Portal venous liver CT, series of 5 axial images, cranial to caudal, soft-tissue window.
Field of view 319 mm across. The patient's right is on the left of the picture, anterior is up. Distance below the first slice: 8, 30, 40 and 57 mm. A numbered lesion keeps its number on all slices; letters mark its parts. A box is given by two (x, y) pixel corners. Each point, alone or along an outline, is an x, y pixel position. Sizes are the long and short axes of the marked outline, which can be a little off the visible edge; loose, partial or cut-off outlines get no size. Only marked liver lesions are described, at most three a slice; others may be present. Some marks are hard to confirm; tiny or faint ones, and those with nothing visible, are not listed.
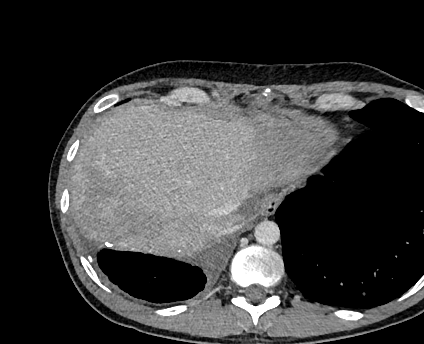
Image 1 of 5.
This slice shows two marked areas that join into one lesion outside it. (1a) Hypoattenuating part, in the right hepatic lobe, posteriorly, at (136, 223). (1b) Slightly hypoattenuating part in the right lobe, at (98, 191). Part 1a measures about 65 HU against about 85 HU in the liver around it.
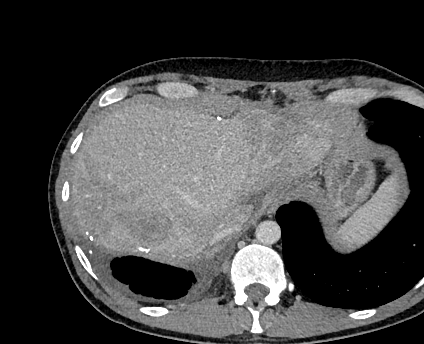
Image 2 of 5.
(1) There is a large mildly hypoattenuating mass in the right liver lobe. It is hypoattenuating to the liver parenchyma by about 15 HU (65 versus 80 HU). Its outline is notched, as when neighboring lesions touch. It lies at (148, 227).
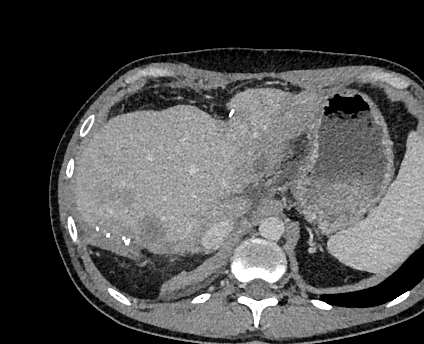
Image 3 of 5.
There are at least three marked areas on this slice; they are parts of at least two liver lesions. (1a) Rounded hypoattenuating, poorly enhancing part, 23 by 22 mm, in the right lobe, toward the back, within (133, 215)-(164, 243). (1b) Slightly hypoattenuating part, in the right liver lobe, at (101, 194). (2) 14 by 13 mm hypoattenuating lesion in the liver, within (252, 157)-(269, 174). Part 1a's attenuation is about 55 HU; the adjacent liver is about 85 HU.
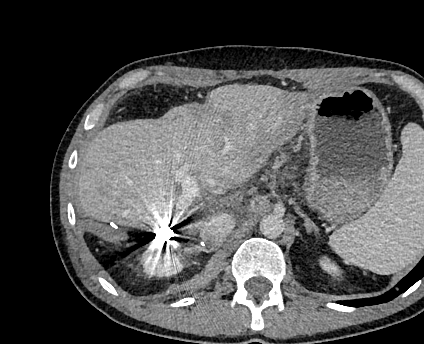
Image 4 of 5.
(1) This slice shows a hypoattenuating lesion in the right liver lobe. This slice passes near its lower end. It is hypoattenuating to the liver parenchyma by about 20 HU (70 versus 90 HU). It lies at (101, 192).
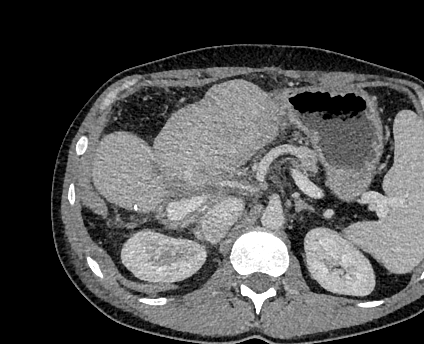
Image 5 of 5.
No liver lesion is outlined on this slice. Liver attenuation is about 90 HU.
Conclusion: Marked liver lesions; areas that are separate on one slice join above or below it.